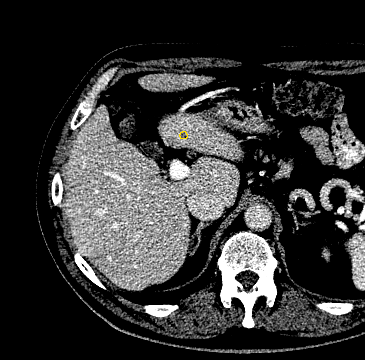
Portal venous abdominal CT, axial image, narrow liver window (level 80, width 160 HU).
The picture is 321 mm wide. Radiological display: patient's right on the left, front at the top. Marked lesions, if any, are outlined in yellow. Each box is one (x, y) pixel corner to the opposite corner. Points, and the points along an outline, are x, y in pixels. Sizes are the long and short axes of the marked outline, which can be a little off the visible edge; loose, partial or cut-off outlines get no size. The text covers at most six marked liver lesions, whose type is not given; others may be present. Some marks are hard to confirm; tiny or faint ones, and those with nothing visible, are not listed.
FINDINGS: A hypoattenuating focal lesion is seen in the liver; it measures about 0.6 cm on this slice. At this size it is too small to characterize.
Impression: Hypoattenuating focal lesion, 6 mm, in the liver.